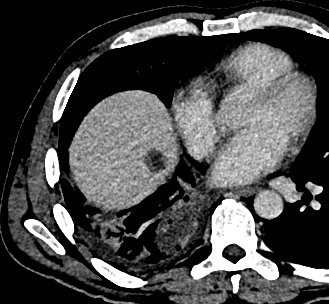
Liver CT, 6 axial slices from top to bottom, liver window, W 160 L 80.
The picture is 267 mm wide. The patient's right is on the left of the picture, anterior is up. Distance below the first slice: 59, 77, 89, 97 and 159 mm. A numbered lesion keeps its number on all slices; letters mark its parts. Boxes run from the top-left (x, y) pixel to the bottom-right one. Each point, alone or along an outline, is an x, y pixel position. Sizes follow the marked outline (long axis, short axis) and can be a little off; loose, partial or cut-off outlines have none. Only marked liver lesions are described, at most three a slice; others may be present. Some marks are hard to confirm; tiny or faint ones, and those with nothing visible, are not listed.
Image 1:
(1) There is a rounded hypoattenuating focal lesion in the right hepatic lobe, measuring about 2.0 x 1.8 cm. Its attenuation is about 35 HU; the adjacent liver is about 90 HU. Its bounding box is (144, 149) to (166, 172).
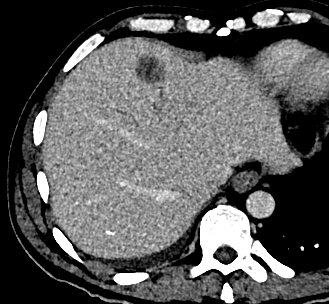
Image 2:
(2) A hypoattenuating lesion is seen in the liver; it measures about 2.6 x 2.1 cm on this slice. Its attenuation is about 50 HU; the adjacent liver is about 95 HU. Its bounding box is (136, 56) to (164, 83).
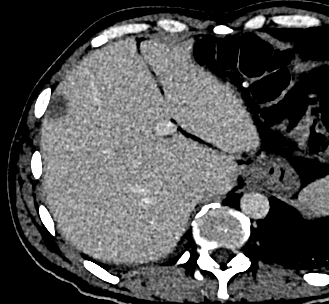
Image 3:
(3) There is an oval hypoattenuating focal lesion in the right hepatic lobe, measuring about 2.1 x 1.5 cm. It is hypoattenuating to the liver parenchyma by about 45 HU (45 versus 90 HU). Position: (48, 95) to (67, 118).
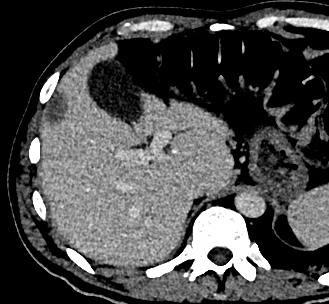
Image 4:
(3) There is a hypoattenuating focal lesion in the right liver lobe, measuring about 2.6 x 1.7 cm. Its attenuation is about 45 HU; the adjacent liver is about 90 HU. Location on the image: (45, 94) to (67, 123).
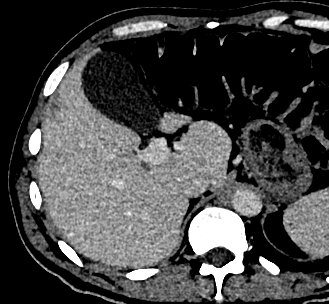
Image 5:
(3) A hypoattenuating lesion is seen in the right hepatic lobe. This slice passes near its lower end. Location on the image: (54, 107).
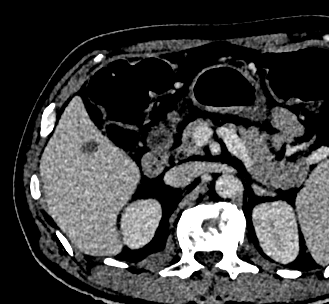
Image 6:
(4) There is an oval hypoattenuating lesion in the right hepatic lobe, measuring about 1.5 x 1.1 cm. Its attenuation is about 45 HU; the adjacent liver is about 95 HU. Its bounding box is (81, 140) to (98, 153).
Conclusion: Four liver lesions are marked in the scan. The largest spans 21 mm transverse, 25 mm anteroposterior and 29 mm craniocaudal, volume about 7 mL. Together the marked lesions hold about 17 mL.